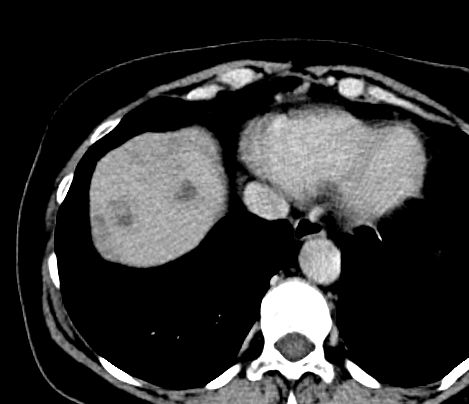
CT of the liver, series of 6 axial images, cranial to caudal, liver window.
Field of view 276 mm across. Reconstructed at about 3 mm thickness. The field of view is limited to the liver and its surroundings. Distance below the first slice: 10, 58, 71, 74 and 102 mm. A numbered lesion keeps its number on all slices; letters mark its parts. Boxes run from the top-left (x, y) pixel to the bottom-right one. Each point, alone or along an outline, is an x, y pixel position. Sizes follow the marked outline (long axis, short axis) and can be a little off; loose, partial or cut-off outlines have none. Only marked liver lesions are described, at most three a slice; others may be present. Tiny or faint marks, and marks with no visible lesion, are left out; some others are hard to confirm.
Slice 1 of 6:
Two focal liver lesions are marked on this slice. (1) Hypoattenuating focal lesion, 19 x 15 mm, in the right liver lobe, within (108, 197) to (134, 227). (2) Rounded hypoattenuating lesion, 14 x 13 mm, in the right liver lobe, within (174, 180) to (197, 202). Lesion 1's attenuation is about 55 HU; the adjacent liver is about 80 HU.
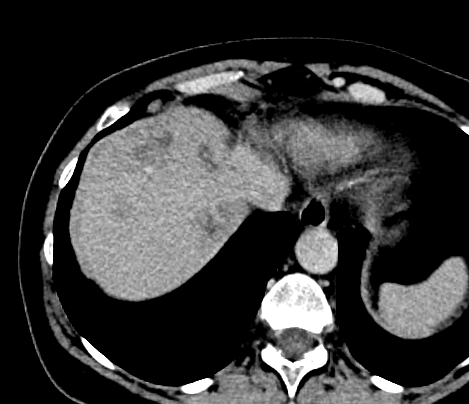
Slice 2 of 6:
Four focal liver lesions are marked on this slice. (3) Slightly hypoattenuating mass lesion, mainly in the right lobe, at (148, 145). This slice passes near its upper end. (4) 25 x 19 mm oval hypoattenuating lesion in the liver, within (198, 203) to (238, 239). (5) Ovoid hypoattenuating lesion, 17 x 10 mm, in the liver, within (197, 145) to (218, 171). Lesion 3's attenuation is about 60 HU; the adjacent liver is about 70 HU.
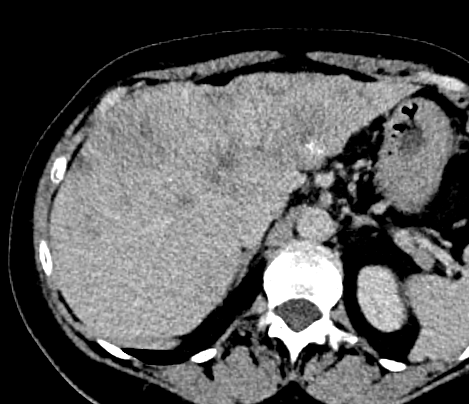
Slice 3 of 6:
There are at least six marked areas on this slice; they are parts of at least five liver lesions. (3a) Heterogeneous part, in the right lobe, anteriorly, at (129, 139). (6) Heterogeneous mass lesion, mostly in the left hepatic lobe, at (306, 125). (7) Hypoattenuating lesion, in the liver, at (222, 167).
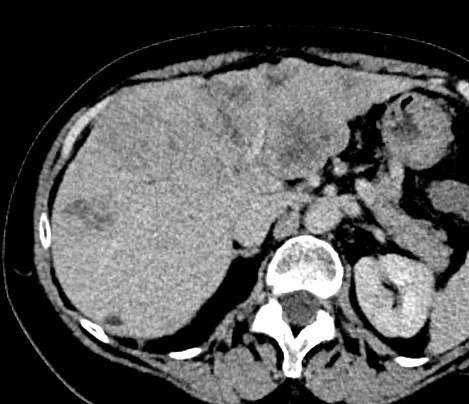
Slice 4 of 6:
This slice shows at least seven marked areas, which belong to at least five liver lesions. (6) 47 x 38 mm hypoattenuating mass lesion mainly in the left lobe, within (270, 98) to (343, 170). (3a) Hypoattenuating part, in the liver, at (219, 101). (3b) Faintly hypoattenuating part in the right hepatic lobe, toward the front, at (128, 139). Lesion 6 is hypoattenuating to the liver parenchyma by about 20 HU (50 versus 70 HU).
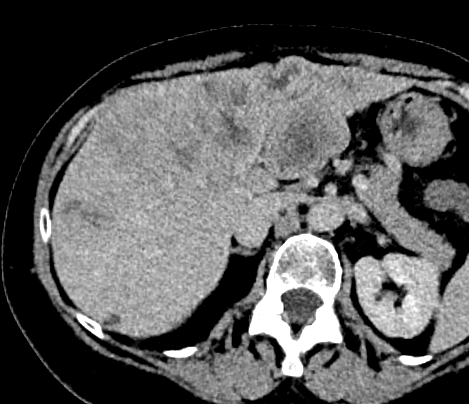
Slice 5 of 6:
This slice shows at least six marked areas, which belong to at least five liver lesions. (3a) Large lobulated hypoattenuating part in the liver, at (215, 114). (6) Hypoattenuating lesion, 49 x 38 mm, mostly in the left hepatic lobe, within (269, 97) to (342, 172). (8) Mildly hypoattenuating mass, in the right hepatic lobe, at (93, 215). Part 3a is hypoattenuating to the liver parenchyma by about 20 HU (55 versus 75 HU). It may consist of adjoining lesions.
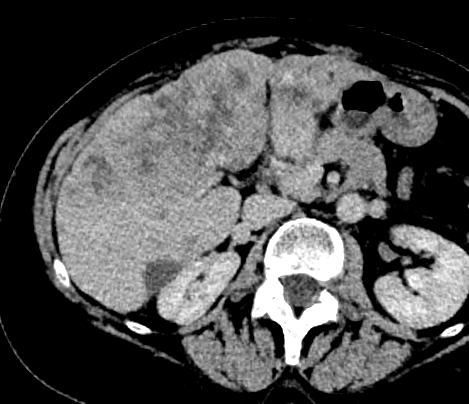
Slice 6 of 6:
There are at least three marked areas on this slice; they are parts of at least two liver lesions. (3a) Large hypoattenuating part, mainly in the right lobe, at (214, 110). (3b) Heterogeneous part in the left lobe, abutting the liver capsule, at (297, 89). (9) 5 mm hypoattenuating focal lesion in the right lobe, within (158, 210) to (165, 218). Lesion 9 is too small to characterize. Part 3a's attenuation is about 55 HU; the adjacent liver is about 75 HU.
Conclusion: The scan holds more than 15 marked liver lesions in both lobes.